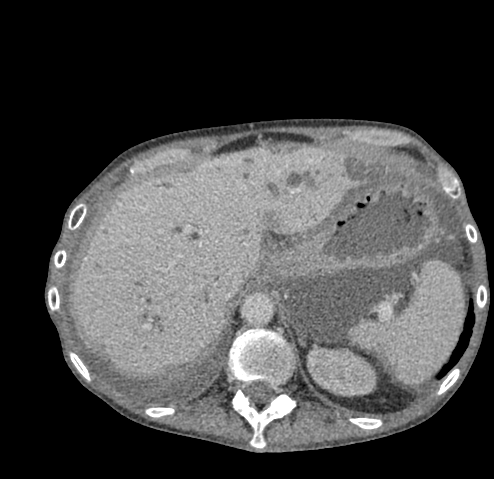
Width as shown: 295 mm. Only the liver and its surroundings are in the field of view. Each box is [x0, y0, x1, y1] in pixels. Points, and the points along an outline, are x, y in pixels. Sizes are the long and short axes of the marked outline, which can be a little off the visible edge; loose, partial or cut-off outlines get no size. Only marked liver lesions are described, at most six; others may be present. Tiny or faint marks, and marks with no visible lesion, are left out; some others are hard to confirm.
Abdominal CT with intravenous contrast, portal venous phase, axial slice, soft-tissue window, W 400 L 40.
This slice shows three marked liver lesions. (1) Hypoattenuating, poorly enhancing lesion in the left liver lobe, at (359, 169). (2) Hypoattenuating lesion, in the left hepatic lobe, at (271, 222). (3) Hypoattenuating lesion, in the left liver lobe, at (281, 149). This slice passes near its upper end. Lesion 1 measures about 35 HU against about 80 HU in the liver around it.